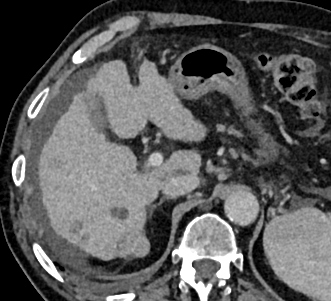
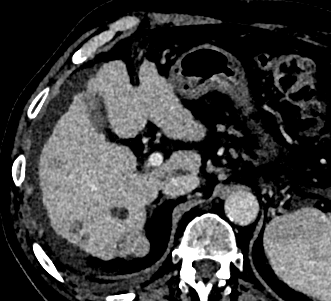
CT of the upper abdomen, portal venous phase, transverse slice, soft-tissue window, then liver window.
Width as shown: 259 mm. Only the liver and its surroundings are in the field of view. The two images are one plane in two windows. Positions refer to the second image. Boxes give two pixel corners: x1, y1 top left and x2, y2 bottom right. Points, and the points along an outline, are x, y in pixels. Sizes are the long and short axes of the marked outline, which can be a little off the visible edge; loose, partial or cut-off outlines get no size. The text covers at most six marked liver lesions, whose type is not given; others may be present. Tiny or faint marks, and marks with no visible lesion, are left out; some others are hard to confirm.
Five focal liver lesions are marked on this slice. (1) Hypoattenuating lesion in the right lobe, posteriorly, at (125, 241). (2) 15 x 10 mm oval hypoattenuating focal lesion in the right hepatic lobe, posteriorly, within x1=110 y1=207 x2=128 y2=219. (3) Hypoattenuating focal lesion, in the right hepatic lobe, at (55, 162). (4) 12 x 8 mm poorly enhancing, hypoattenuating lesion in the right lobe, posteriorly, within x1=70 y1=220 x2=82 y2=233. (5) 8 mm hypoattenuating focal lesion in the right hepatic lobe, posteriorly, within x1=80 y1=234 x2=88 y2=243. At this size, lesion 5 is too small to characterize. Lesion 1 is hypoattenuating to the liver parenchyma by about 20 HU (70 versus 90 HU).